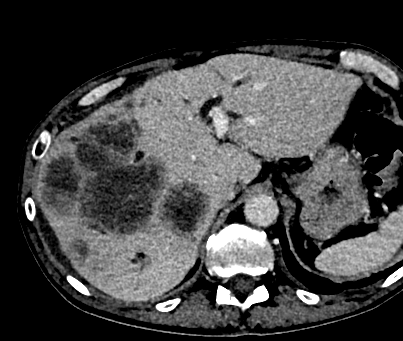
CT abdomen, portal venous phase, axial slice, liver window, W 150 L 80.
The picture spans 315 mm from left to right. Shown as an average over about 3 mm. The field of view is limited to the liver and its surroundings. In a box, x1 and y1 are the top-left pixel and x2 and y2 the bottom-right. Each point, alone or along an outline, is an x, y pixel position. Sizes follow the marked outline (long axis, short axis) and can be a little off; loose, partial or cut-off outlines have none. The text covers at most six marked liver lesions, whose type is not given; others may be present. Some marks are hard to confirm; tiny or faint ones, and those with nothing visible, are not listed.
One marked liver lesion appears as four separate parts on this slice. (1a) 10.0 x 9.3 cm hypoattenuating, poorly enhancing part in the right lobe, outline 110,115 121,120 134,120 139,128 135,158 157,160 165,170 165,186 147,223 130,233 92,228 82,217 77,205 62,213 44,205 41,200 42,179 48,164 62,155 73,157 79,139 91,126 105,121. (1b) Round hypoattenuating, poorly enhancing part, 4.4 x 4.0 cm, mostly in the right hepatic lobe, outline 184,181 196,184 206,194 208,198 208,209 204,217 196,229 187,236 182,236 176,233 165,222 161,220 158,213 158,203 166,193 167,189 176,186. (1c) 1.7 x 1.3 cm oval hypoattenuating, poorly enhancing part in the right liver lobe, posteriorly, outline 77,240 82,241 87,247 87,255 82,260 77,258 71,248. (1d) Hypoattenuating part, 0.8 cm, in the right lobe, anteriorly, outline 128,99 132,101 132,106 130,108 127,108 124,104 125,101. Part 1a's attenuation is about 35 HU; the adjacent liver is about 85 HU.